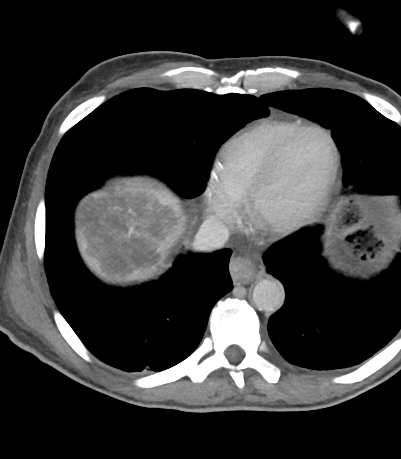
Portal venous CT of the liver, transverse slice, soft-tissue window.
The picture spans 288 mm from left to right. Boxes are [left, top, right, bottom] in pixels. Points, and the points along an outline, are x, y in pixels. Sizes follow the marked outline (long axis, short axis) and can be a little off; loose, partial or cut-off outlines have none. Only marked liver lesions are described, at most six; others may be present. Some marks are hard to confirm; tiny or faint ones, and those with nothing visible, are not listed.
- Findings: There is a large rounded mass mainly in the right lobe, subcapsular. This slice passes near its upper end.
- Position: (122, 231).
- Impression: Large rounded mass mainly in the right lobe on this slice.